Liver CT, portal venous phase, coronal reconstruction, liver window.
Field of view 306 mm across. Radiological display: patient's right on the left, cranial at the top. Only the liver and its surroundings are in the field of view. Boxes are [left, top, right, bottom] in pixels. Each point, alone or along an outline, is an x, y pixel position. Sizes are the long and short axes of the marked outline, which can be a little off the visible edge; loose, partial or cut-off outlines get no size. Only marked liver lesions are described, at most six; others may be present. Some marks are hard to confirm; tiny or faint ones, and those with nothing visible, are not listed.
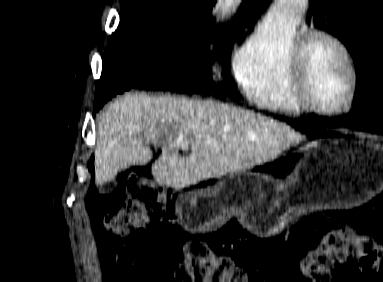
Faintly hypoattenuating lesion in the liver, about 28 x 23 mm. It is hypoattenuating to the liver parenchyma by about 15 HU (80 versus 95 HU). Its edge follows 154,119 161,119 162,122 164,122 165,119 168,119 169,122 176,122 178,137 175,138 173,143 167,143 166,146 156,146 156,144 152,143 148,137 145,137 144,131 146,130 147,125 150,125.